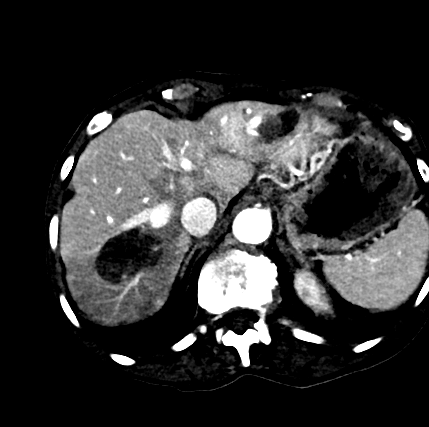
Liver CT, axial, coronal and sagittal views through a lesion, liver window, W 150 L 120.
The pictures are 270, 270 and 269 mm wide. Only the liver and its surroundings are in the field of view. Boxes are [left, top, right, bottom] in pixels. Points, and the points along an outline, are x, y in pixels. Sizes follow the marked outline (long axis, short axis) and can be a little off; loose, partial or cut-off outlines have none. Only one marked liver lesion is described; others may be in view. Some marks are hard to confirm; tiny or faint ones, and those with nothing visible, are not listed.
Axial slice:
There is an ovoid hypoattenuating focal lesion in the left liver lobe, measuring about 27 x 16 mm. It measures about 65 HU against about 135 HU in the liver around it. Its attenuation is heterogeneous. It is well defined. It lies within [259, 110, 297, 141].
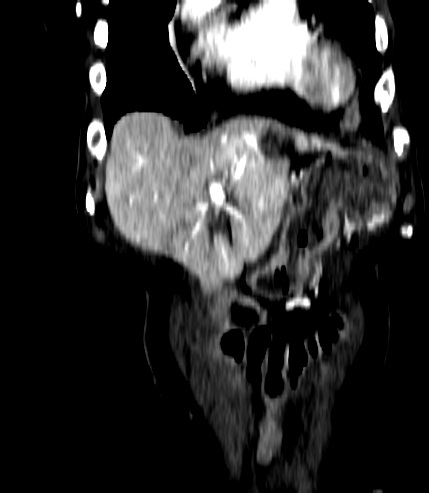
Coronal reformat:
24 x 17 mm. Its bounding box is [259, 131, 295, 158].
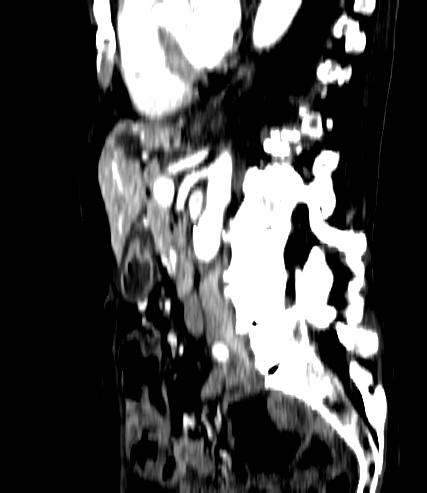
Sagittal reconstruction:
20 x 16 mm. Location on the image: [115, 131, 141, 158].
Summary: The lesion spans 25 mm transverse, 20 mm anteroposterior and 18 mm craniocaudal, volume about 4.2 mL.